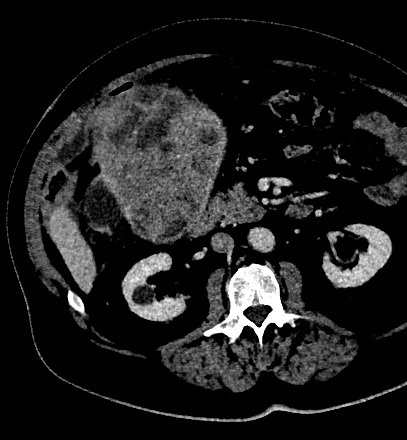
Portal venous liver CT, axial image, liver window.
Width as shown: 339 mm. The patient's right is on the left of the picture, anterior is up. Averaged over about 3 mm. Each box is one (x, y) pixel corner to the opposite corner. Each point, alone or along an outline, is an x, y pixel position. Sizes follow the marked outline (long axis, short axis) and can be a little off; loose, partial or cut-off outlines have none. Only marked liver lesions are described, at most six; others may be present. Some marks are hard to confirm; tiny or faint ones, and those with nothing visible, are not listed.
{"findings": "A hypoattenuating lesion is seen in the liver, abutting the liver capsule; it measures about 13.3 x 11.0 cm on this slice.", "appearance": "It measures about 60 HU against about 100 HU in the liver around it. It enhances only in part, measuring from about 20 to 85 HU.", "position": "Its outline runs through 143,82 162,85 177,95 181,103 197,103 207,107 216,115 223,131 219,155 193,213 174,235 161,240 140,237 127,226 116,198 93,157 95,114 108,104 124,101.", "impression": "Hypoattenuating lesion in the liver, up to 13.3 cm here."}